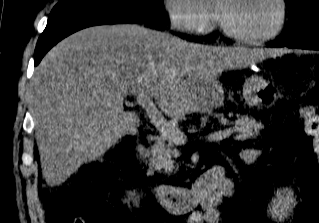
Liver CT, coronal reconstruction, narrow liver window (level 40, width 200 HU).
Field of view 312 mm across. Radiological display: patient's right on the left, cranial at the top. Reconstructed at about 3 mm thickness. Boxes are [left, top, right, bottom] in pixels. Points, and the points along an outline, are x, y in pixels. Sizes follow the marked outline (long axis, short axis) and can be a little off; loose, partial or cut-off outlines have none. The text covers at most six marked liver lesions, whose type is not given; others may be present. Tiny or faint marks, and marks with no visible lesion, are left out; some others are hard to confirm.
There is a lobulated lesion in the left hepatic lobe. It may consist of adjoining lesions. Position: (203, 87).